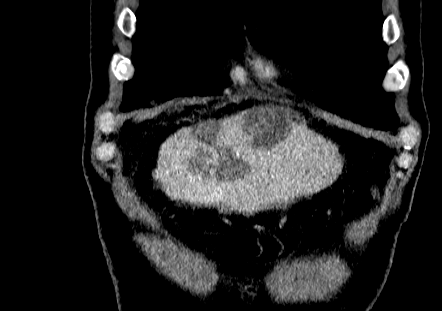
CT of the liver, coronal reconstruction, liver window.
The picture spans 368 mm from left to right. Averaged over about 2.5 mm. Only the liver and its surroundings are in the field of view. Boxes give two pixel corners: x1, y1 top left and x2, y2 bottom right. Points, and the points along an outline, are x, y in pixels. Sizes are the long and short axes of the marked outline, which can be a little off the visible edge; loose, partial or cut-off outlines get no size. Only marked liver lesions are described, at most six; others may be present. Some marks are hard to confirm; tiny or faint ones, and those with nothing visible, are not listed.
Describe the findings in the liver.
This plane shows two marked areas that join into one lesion outside it. (1a) Lobulated hypoattenuating part, 61 x 37 mm overall, in the left hepatic lobe, within x1=188 y1=121 x2=250 y2=182. (1b) 49 x 38 mm hypoattenuating part in the left lobe, abutting the liver capsule, within x1=241 y1=103 x2=299 y2=149.
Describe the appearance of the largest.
Part 1a's attenuation is about 50 HU; the adjacent liver is about 90 HU. Its outline is notched, as when neighboring lesions touch.